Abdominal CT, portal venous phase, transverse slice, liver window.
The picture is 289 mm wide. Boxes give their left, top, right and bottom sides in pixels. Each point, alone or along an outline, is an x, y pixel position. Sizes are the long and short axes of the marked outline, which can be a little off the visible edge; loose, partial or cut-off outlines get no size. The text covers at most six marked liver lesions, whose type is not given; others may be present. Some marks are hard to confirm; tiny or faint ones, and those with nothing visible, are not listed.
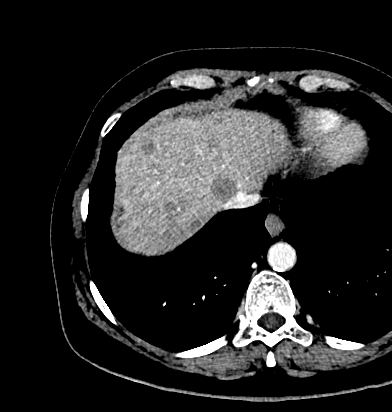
Findings: At least two marked liver lesions are seen on this slice. (1) Rounded hypoattenuating lesion, 2.0 x 1.8 cm, in the liver, outline (218, 176) (227, 177) (231, 179) (235, 184) (236, 191) (234, 195) (226, 201) (218, 199) (211, 190) (211, 185) (214, 179). (2) 1.0 x 1.0 cm rounded hypoattenuating focal lesion in the right liver lobe, toward the front, outline (147, 141) (151, 142) (154, 146) (154, 150) (150, 153) (145, 153) (142, 150) (143, 143). Lesion 1's attenuation is about 70 HU; the adjacent liver is about 100 HU.
Impression: Multiple liver lesions, up to 2.0 cm here.